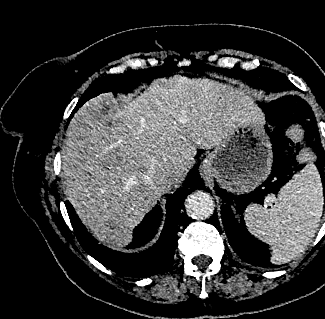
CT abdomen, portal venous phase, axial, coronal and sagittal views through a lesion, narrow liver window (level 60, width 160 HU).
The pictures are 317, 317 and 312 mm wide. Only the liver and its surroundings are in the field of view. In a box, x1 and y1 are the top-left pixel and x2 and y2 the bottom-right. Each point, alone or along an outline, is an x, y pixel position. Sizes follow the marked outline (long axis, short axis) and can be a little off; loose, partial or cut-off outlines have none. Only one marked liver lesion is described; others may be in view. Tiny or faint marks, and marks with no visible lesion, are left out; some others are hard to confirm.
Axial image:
There is a faintly hypoattenuating lesion mostly in the right hepatic lobe. It measures about 55 HU against about 70 HU in the liver around it. It lies at (106, 112).
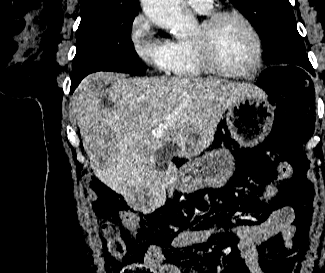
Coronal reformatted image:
It lies at (106, 91).
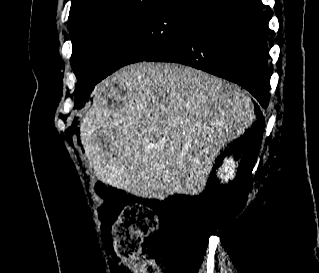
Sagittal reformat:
30 by 25 mm. Its outline runs through 111,81 120,82 124,85 126,89 126,94 124,97 122,105 115,110 109,110 107,108 105,101 100,94 101,90.
Impression: Faintly hypoattenuating lesion mostly in the right hepatic lobe.